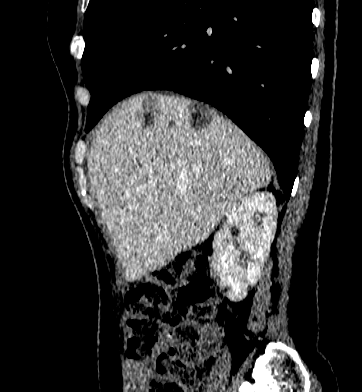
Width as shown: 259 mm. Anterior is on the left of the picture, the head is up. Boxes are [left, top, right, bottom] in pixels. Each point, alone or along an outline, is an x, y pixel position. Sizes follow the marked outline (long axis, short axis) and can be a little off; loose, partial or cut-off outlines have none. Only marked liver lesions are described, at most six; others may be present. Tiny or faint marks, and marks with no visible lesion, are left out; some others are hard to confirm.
Portal venous liver CT, sagittal reformat, narrow liver window (level 80, width 160 HU).
There are three marked areas on this plane; they are parts of two liver lesions. (1) Hypoattenuating, poorly enhancing lesion, 2.1 x 1.8 cm, in the right hepatic lobe, subcapsular, outline 192,102 204,103 210,107 212,116 208,125 203,129 196,130 193,129 190,125 188,118 188,107. (2a) 2.1 x 1.7 cm hypoattenuating part in the liver, outline 149,98 155,99 159,103 161,116 158,122 154,125 145,126 138,118 137,114 141,108 142,103. (2b) 0.5 cm hypoattenuating part in the right hepatic lobe, outline 169,121 172,121 172,126 169,126. Lesion 1's attenuation is about 50 HU; the adjacent liver is about 105 HU.